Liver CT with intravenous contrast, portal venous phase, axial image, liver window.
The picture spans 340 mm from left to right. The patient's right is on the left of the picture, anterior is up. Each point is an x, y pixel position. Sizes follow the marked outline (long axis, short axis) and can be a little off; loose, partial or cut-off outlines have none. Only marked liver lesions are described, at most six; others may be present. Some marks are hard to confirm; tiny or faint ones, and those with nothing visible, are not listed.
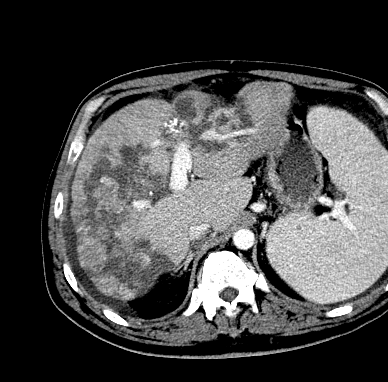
This slice shows three marked areas that join into one lesion outside it. (1a) Poorly enhancing, hypoattenuating part, 13.1 x 7.2 cm overall, mainly in the right lobe, at (109, 189). (1b) Large lobulated part with heterogeneous contrast enhancement, mainly in the left lobe, at (222, 123). (1c) Hypoattenuating part in the liver, at (169, 148). Part 1a is hypoattenuating to the liver parenchyma by about 30 HU (50 versus 80 HU). Its outline is notched, as when neighboring lesions touch.